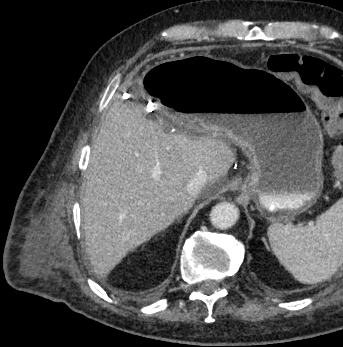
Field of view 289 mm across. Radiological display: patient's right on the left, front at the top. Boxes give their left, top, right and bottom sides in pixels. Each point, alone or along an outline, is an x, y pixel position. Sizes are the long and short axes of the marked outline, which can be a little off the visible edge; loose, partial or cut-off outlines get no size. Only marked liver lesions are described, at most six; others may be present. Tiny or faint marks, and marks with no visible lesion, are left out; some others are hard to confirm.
Abdominal CT with intravenous contrast, portal venous phase, axial slice, soft-tissue window.
No liver lesion is outlined on this slice. The liver measures about 100 HU.